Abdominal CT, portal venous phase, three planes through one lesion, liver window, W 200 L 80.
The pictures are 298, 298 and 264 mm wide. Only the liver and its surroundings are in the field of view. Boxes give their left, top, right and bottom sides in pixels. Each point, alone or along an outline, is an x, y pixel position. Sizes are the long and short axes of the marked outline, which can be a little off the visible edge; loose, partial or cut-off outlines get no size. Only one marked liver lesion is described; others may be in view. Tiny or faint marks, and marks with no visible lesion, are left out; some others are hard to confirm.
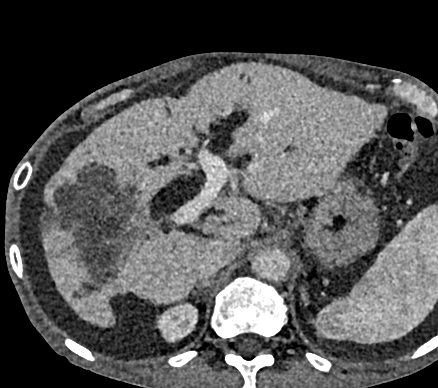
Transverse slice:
This slice shows a large lobulated hypoattenuating, poorly enhancing lesion in the right liver lobe. Its attenuation is about 50 HU; the adjacent liver is about 95 HU. It may consist of adjoining lesions. It lies at (104, 221).
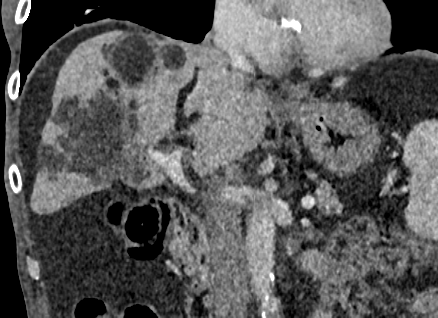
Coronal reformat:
81 by 74 mm. Location on the image: left=38, top=91, right=150, bottom=186.
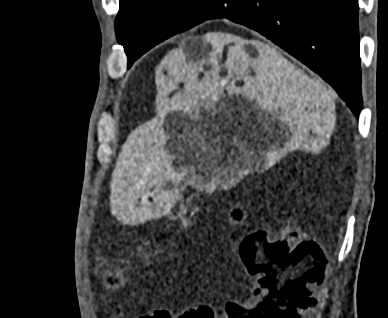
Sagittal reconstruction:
88 by 66 mm. Location on the image: left=162, top=91, right=290, bottom=187.
Conclusion: Large lobulated hypoattenuating, poorly enhancing lesion in the right liver lobe.